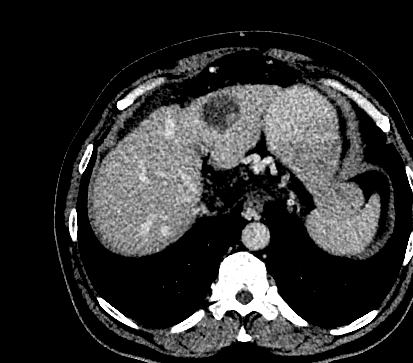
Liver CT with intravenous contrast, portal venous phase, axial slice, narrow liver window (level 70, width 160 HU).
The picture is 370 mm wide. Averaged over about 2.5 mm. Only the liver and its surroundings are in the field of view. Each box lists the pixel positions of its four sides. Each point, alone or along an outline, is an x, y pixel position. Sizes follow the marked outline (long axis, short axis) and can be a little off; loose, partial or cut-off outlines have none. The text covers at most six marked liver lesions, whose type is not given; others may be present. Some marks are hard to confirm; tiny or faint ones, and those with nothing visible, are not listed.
There is a round hypoattenuating, poorly enhancing lesion in the liver, measuring about 35 by 33 mm. It measures about 35 HU against about 85 HU in the liver around it. Its outline runs through (218, 94) (225, 94) (231, 96) (236, 101) (239, 107) (238, 119) (231, 126) (222, 131) (219, 131) (210, 127) (207, 125) (202, 118) (202, 108) (204, 104) (211, 97).